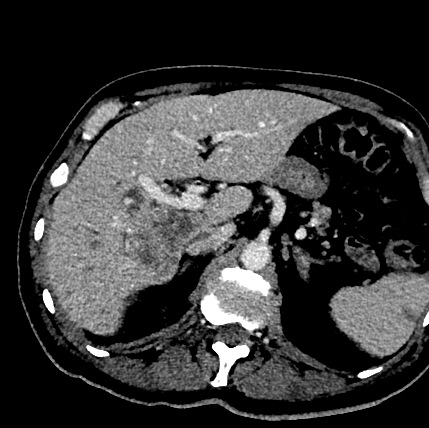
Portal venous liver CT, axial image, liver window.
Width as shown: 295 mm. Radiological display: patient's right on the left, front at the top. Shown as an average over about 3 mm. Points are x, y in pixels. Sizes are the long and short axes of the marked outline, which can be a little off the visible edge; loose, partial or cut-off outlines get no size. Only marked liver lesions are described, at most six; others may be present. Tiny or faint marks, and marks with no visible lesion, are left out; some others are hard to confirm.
At least three marked liver lesions are seen on this slice. (1) 50 by 43 mm round hypoattenuating lesion mainly in the right lobe, at (161, 235). (2) Rounded poorly enhancing, hypoattenuating lesion, 17 by 14 mm, in the right hepatic lobe, at (134, 197). (3) 6 mm hypoattenuating lesion in the right hepatic lobe, at (94, 244). Lesion 3 is too small to characterize. Lesion 1's attenuation is about 65 HU; the adjacent liver is about 90 HU.